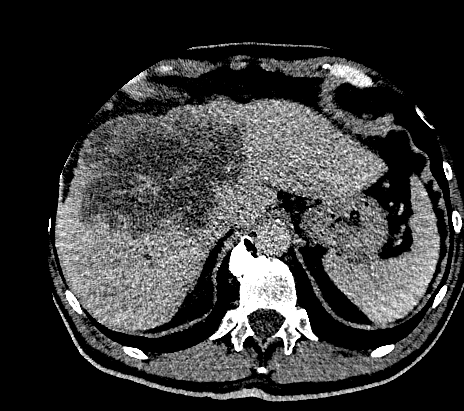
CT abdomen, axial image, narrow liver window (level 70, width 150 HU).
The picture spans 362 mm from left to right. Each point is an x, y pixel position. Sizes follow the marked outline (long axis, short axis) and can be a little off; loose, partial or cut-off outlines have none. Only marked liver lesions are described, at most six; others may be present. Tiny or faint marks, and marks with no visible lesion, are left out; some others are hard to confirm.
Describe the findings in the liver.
There is a hypoattenuating lesion in the liver, measuring about 145 by 108 mm.
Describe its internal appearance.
It measures about 40 HU against about 80 HU in the liver around it.